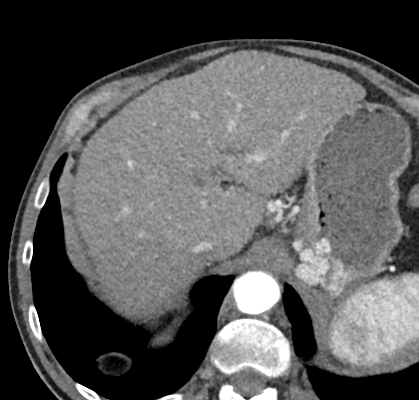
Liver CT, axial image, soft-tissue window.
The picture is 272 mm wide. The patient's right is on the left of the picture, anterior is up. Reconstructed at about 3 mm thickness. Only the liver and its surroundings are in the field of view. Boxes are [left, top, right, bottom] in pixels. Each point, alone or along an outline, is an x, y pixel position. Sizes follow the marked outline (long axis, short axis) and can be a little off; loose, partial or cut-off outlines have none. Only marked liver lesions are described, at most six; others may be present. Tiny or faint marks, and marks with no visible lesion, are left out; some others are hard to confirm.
Hypoattenuating focal lesion in the liver. It is larger on the slices below. It lies at (198, 180).